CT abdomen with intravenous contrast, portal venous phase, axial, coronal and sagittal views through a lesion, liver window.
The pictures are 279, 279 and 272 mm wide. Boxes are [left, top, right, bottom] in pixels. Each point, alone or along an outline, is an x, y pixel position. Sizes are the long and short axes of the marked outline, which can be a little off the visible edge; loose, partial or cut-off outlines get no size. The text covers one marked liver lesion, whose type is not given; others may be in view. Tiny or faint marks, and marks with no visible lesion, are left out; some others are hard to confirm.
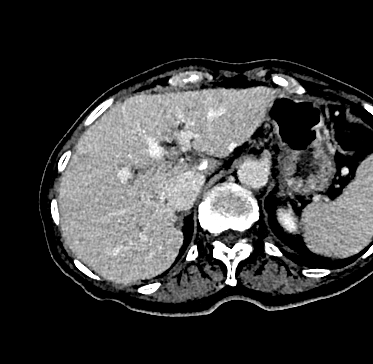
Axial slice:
This slice shows a hypoattenuating lesion in the liver, about 18 x 9 mm. It is hypoattenuating to the liver parenchyma by about 25 HU (75 versus 100 HU). Position: [189, 154, 209, 170].
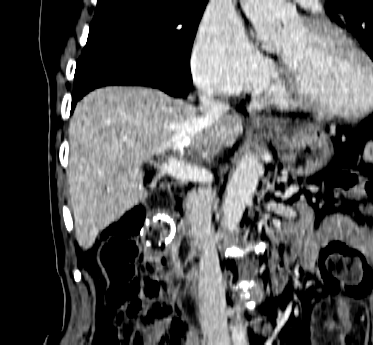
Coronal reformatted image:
Position: (197, 157).
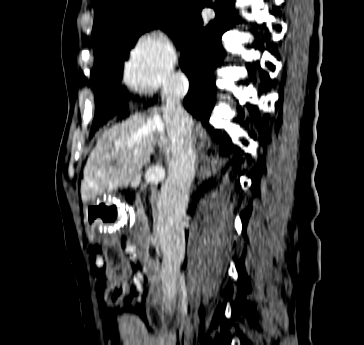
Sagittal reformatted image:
It lies at (160, 155).
IMPRESSION: Hypoattenuating lesion in the liver.